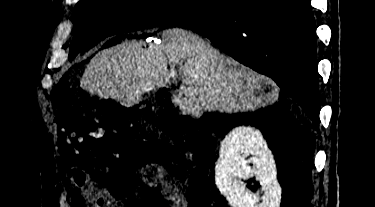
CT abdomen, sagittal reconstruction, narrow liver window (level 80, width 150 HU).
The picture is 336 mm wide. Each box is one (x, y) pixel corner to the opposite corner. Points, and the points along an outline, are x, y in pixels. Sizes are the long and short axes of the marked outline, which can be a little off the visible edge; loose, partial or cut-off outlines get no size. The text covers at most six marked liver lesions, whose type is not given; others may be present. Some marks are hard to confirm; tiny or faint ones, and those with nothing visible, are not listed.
Hypoattenuating lesion in the right liver lobe, about 1.9 x 1.1 cm. It is hypoattenuating to the liver parenchyma by about 35 HU (40 versus 75 HU). It lies within (254, 81) to (273, 96).